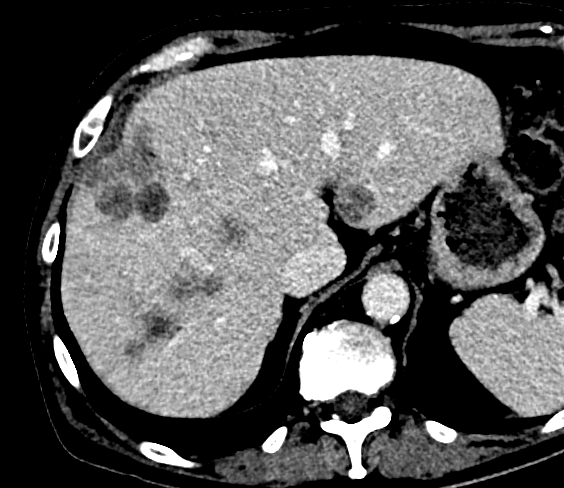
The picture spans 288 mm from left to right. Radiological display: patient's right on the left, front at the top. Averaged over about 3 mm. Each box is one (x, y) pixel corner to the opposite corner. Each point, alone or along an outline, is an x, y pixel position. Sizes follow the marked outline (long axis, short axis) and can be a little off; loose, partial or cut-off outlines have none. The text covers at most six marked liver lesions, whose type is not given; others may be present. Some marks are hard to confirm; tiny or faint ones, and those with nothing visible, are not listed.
Portal venous CT of the liver, axial slice, liver window.
FINDINGS: There are five marked areas on this slice; they are parts of three liver lesions. (1) Lobulated hypoattenuating mass lesion, in the right lobe, at (134, 159). This slice passes near its upper end. (2a) Lobulated poorly enhancing, hypoattenuating part in the right lobe, posteriorly, at (156, 326). It is larger on the slices above. (3) 21 by 20 mm round hypoattenuating lesion in the liver, abutting the liver capsule, outline 351,185 359,185 367,189 375,200 375,207 371,213 354,224 342,219 338,215 335,205 335,199 339,192. (2b) Hypoattenuating part, in the right liver lobe, at (189, 283). This slice passes near its lower end. (2c) Rounded hypoattenuating part, in the liver, at (231, 231). This slice passes near its lower end. Lesion 1's attenuation is about 65 HU; the adjacent liver is about 105 HU. It enhances only in part, measuring from about 35 to 90 HU. It may consist of adjoining lesions.
Summary: Multiple liver lesions. All are hypoattenuating to the liver.